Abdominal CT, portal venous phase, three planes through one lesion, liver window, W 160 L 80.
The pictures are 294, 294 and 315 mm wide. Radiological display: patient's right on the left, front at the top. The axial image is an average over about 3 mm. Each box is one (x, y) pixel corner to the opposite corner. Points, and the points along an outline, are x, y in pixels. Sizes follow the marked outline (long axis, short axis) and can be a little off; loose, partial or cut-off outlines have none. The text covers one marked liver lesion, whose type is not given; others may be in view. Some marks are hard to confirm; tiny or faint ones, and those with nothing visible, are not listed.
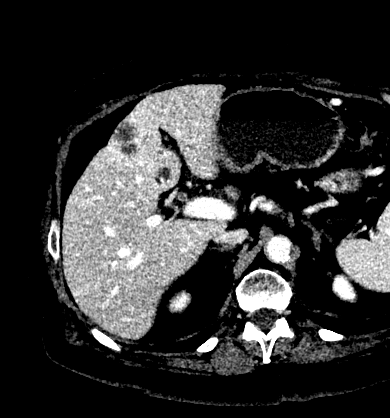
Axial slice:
An oval hypoattenuating lesion is seen in the right lobe; it measures about 13 x 10 mm on this slice. It measures about 40 HU against about 115 HU in the liver around it. It is well defined. Location on the image: (156, 167) to (170, 182).
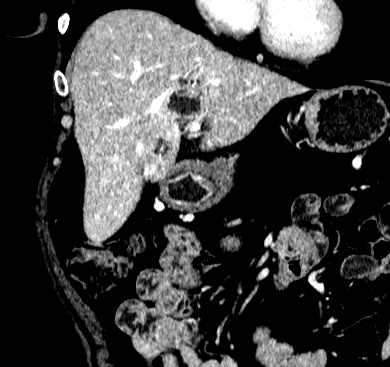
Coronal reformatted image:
13 x 10 mm. Location on the image: (156, 138) to (168, 154).
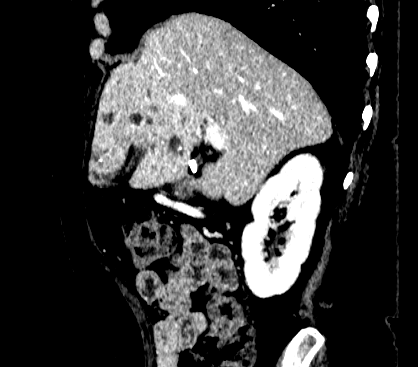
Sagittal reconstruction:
14 x 11 mm. It lies within (168, 137) to (182, 154).
Summary: The lesion is 1.1 x 1.2 x 1.4 cm in extent (transverse x anteroposterior x craniocaudal), about 0.9 mL.